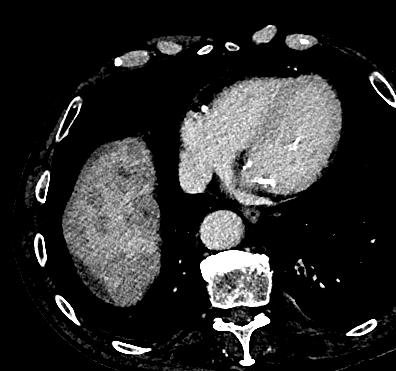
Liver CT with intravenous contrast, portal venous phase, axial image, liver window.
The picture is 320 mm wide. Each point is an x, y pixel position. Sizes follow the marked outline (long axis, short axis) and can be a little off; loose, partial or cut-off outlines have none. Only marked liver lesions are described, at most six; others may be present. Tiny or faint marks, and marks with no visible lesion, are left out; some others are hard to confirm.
This slice shows at least four marked areas, which belong to at least three liver lesions. (1a) Hypoattenuating part, in the right lobe, at (145, 209). It is larger on the slices below. (1b) Slightly hypoattenuating part in the right liver lobe, at (95, 199). This slice passes near its upper end. (2) Oval hypoattenuating lesion, 15 by 10 mm, in the right lobe, at (101, 224). (3) Hypoattenuating lesion in the right hepatic lobe, at (122, 173). Part 1a's attenuation is about 60 HU; the adjacent liver is about 85 HU.